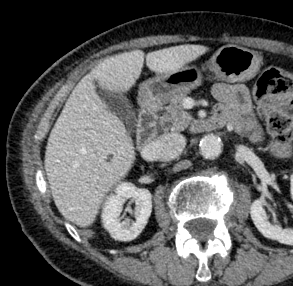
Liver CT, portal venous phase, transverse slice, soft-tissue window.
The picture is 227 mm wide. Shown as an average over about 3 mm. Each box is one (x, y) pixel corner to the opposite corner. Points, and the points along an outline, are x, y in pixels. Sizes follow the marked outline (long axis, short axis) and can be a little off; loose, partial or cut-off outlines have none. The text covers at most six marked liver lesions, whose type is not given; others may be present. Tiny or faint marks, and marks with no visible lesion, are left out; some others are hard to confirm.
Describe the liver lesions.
Hypoattenuating lesion in the right liver lobe, about 8 by 6 mm. It is too small to characterize.
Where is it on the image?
It lies within (105, 154) to (112, 162).